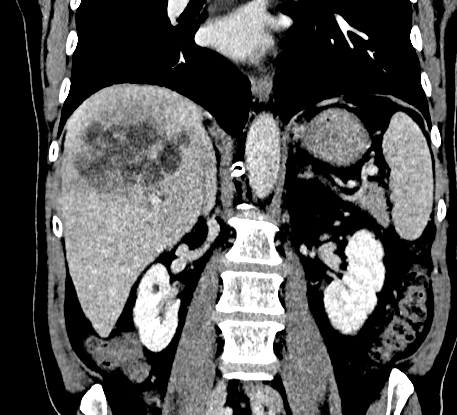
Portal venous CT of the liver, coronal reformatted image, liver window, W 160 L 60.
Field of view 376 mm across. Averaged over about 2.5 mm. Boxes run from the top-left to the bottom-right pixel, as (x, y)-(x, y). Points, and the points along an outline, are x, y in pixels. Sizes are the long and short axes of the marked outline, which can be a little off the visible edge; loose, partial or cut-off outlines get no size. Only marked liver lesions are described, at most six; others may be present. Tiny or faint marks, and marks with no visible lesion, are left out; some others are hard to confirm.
Large lobulated poorly enhancing, hypoattenuating lesion in the right lobe. Its attenuation is about 40 HU; the adjacent liver is about 80 HU. It may consist of adjoining lesions. It lies at (120, 152).